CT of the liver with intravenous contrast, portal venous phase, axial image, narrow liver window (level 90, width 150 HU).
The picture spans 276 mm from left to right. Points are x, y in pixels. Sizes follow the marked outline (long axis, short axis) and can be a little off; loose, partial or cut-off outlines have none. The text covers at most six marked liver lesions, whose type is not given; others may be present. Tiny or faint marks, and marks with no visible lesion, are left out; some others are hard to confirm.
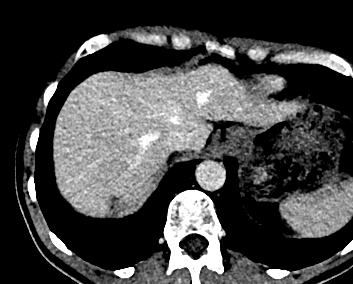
FINDINGS: A hypoattenuating focal lesion is seen in the right lobe, posteriorly; it measures about 13 x 10 mm on this slice. It measures about 70 HU against about 110 HU in the liver around it. It lies at (114, 202).
Impression: Hypoattenuating focal lesion in the right lobe, 1.3 cm on this slice.